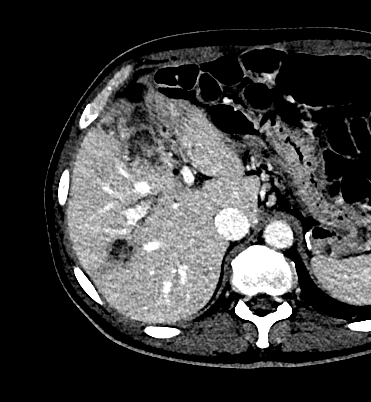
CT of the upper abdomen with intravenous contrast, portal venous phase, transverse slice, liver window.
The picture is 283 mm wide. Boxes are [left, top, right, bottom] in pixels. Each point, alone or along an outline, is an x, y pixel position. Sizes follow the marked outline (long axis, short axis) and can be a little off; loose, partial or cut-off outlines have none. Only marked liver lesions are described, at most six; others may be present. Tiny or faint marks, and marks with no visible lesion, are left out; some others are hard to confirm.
At least two marked liver lesions are seen on this slice. (1) Lobulated hypoattenuating mass lesion mostly in the right hepatic lobe, at (142, 131). (2) Rounded hypoattenuating focal lesion, 21 x 19 mm, in the right hepatic lobe, outline 117,239 125,239 132,247 131,256 129,260 124,263 110,262 107,258 108,248 110,244. Lesion 1's attenuation is about 75 HU; the adjacent liver is about 110 HU. It shows heterogeneous contrast enhancement, from about 40 to 110 HU. Its outline is notched, as when neighboring lesions touch.